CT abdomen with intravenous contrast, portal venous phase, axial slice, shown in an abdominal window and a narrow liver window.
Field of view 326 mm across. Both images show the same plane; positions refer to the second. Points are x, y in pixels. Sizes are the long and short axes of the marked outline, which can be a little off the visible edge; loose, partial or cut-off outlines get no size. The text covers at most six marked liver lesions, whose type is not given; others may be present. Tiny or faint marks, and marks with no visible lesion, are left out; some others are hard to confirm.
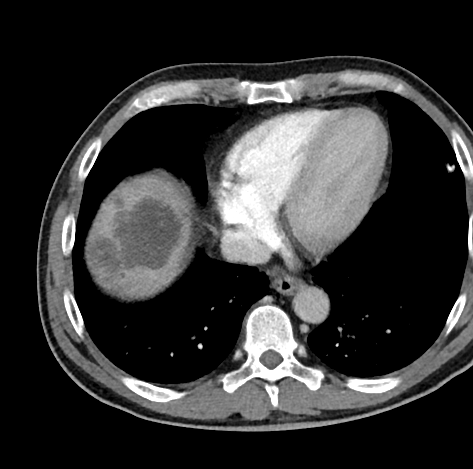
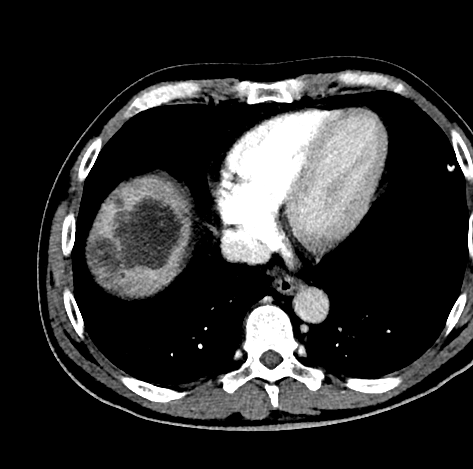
FINDINGS: Large hypoattenuating focal lesion in the right hepatic lobe. It is larger on the slices below. It measures about 15 HU against about 70 HU in the liver around it. It could be a cluster of lesions or two adjacent lesions that have merged. Location on the image: (145, 235).
IMPRESSION: Large hypoattenuating focal lesion in the right hepatic lobe on this slice.